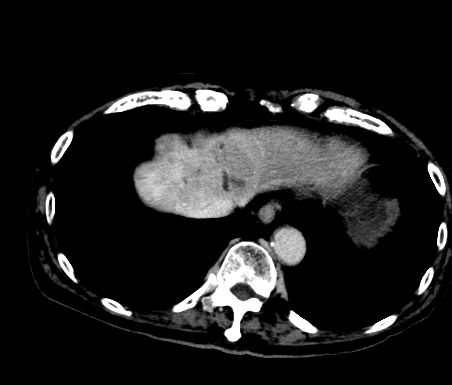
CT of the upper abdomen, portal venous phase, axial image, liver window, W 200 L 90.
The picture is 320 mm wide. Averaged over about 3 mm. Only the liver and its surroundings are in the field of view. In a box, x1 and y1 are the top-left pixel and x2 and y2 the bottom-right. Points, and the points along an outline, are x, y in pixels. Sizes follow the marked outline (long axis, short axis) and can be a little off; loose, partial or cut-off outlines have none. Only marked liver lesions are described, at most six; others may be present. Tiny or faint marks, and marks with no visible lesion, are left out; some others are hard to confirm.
There is a large lesion with heterogeneous enhancement in the liver. It ranges from about 70 to 135 HU. It lies at (221, 171).